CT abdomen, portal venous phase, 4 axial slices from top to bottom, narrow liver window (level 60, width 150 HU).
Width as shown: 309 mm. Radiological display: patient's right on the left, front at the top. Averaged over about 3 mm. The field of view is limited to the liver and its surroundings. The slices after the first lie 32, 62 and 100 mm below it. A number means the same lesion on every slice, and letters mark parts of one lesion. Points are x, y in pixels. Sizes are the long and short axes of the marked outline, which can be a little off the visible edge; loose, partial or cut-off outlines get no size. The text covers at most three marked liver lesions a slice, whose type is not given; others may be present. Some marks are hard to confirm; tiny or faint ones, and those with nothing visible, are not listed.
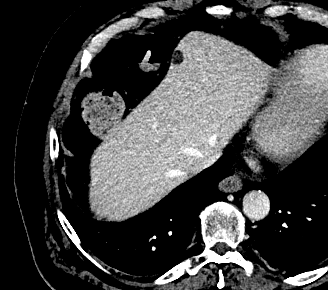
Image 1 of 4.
(1) This slice shows a rounded hypoattenuating focal lesion in the left hepatic lobe, subcapsular, about 1.4 x 1.2 cm. It is hypoattenuating to the liver parenchyma by about 75 HU (10 versus 85 HU). Its margin is well defined. Location on the image: (177, 57).
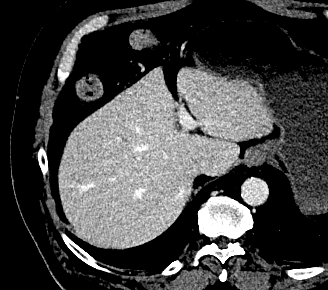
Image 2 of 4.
No marked lesion here. The liver measures about 85 HU.
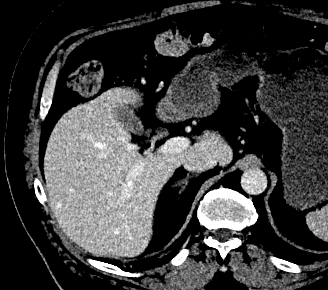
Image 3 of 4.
No marked lesion here. The liver measures about 85 HU.
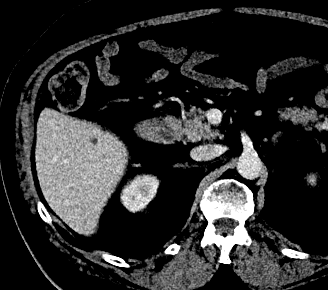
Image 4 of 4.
(2) Hypoattenuating lesion in the right hepatic lobe, about 0.8 cm. It is too small to characterize. Position: (94, 141).
Conclusion: Two liver lesions are marked in the scan in both lobes. The largest is 1.2 x 1.4 x 1.3 cm in extent (transverse x anteroposterior x craniocaudal), about 1 mL. Together the marked lesions hold about 1.2 mL.